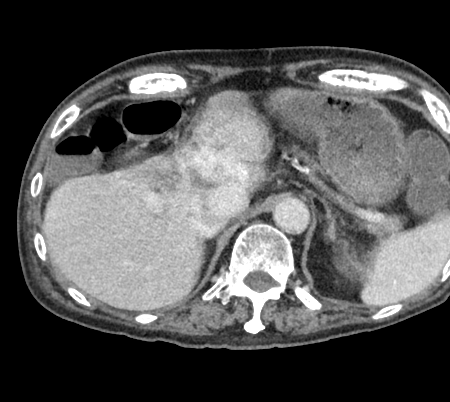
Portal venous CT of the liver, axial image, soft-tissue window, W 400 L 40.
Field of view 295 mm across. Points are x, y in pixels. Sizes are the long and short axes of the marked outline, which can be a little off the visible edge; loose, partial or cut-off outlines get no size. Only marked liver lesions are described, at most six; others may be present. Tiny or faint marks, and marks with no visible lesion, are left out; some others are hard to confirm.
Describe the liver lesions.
Mass with heterogeneous enhancement in the liver.
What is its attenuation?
It ranges from about 80 to 195 HU.
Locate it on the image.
Position: (238, 175).